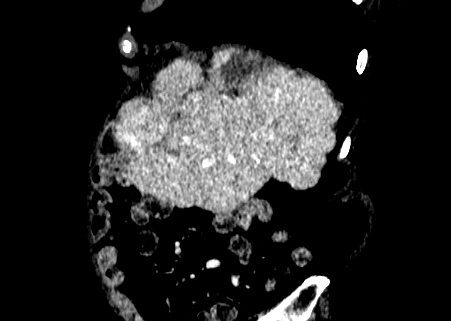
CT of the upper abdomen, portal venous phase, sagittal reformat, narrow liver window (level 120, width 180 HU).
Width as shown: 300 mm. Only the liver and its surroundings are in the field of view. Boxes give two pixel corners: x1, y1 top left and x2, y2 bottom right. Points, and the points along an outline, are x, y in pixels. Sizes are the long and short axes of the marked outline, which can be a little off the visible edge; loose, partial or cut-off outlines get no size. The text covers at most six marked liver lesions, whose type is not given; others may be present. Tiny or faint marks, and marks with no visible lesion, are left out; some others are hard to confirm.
On this image: This plane shows two marked liver lesions. (1) Oval hypoattenuating lesion, 33 by 23 mm, in the right hepatic lobe, outline 236,48 247,48 251,51 258,60 258,68 249,78 239,94 232,95 228,94 224,89 219,68 223,60. (2) Hypoattenuating lesion, in the right liver lobe, subcapsular, at (300, 74). Lesion 1 is hypoattenuating to the liver parenchyma by about 60 HU (80 versus 140 HU).
IMPRESSION: Multiple liver lesions in the right lobe, up to 3.3 cm here.